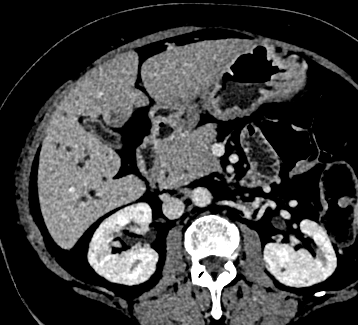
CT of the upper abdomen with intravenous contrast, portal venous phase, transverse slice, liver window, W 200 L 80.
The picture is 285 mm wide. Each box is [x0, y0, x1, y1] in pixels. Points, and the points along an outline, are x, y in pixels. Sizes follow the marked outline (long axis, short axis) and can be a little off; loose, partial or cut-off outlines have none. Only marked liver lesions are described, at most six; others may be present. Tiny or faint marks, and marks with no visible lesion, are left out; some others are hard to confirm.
{"findings": "A round hypoattenuating focal lesion is seen in the liver, abutting the liver capsule; it measures about 13 x 12 mm on this slice.", "appearance": "Its attenuation is about 60 HU; the adjacent liver is about 85 HU.", "position": "[109, 110, 123, 124].", "impression": "Round hypoattenuating focal lesion in the liver, 1.3 cm on this slice."}